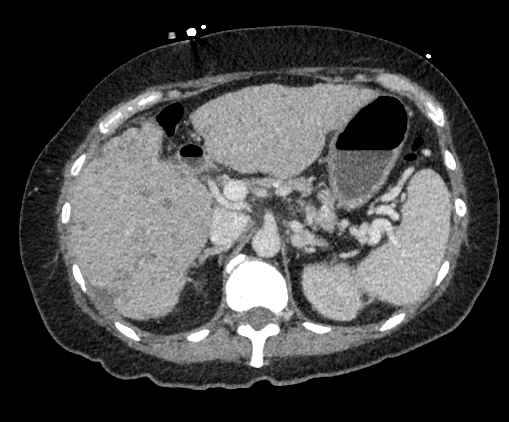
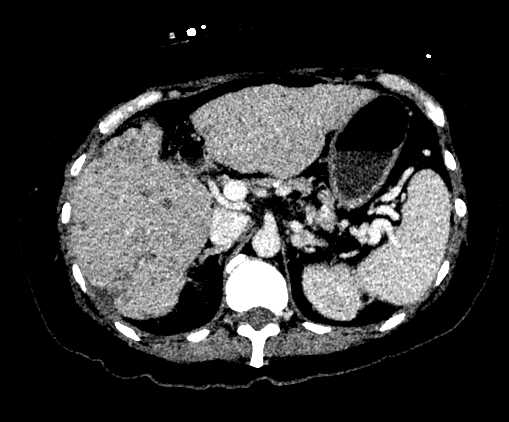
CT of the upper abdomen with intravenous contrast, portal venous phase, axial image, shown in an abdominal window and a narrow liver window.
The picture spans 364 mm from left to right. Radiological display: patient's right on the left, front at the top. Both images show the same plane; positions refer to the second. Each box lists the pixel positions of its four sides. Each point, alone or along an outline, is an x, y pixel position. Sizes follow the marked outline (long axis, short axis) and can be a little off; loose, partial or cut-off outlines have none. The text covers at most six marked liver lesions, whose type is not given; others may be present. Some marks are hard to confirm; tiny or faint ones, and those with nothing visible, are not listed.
At least three marked liver lesions are seen on this slice. (1) Hypoattenuating lesion in the right lobe, at (141, 260). (2) Hypoattenuating lesion, 7 mm, in the right lobe, within left=164, top=199, right=171, bottom=208. (3) Hypoattenuating lesion, 6 mm, in the right liver lobe, within left=80, top=221, right=86, bottom=229. Lesions 2 and 3 are too small to characterize. Lesion 1 measures about 65 HU against about 95 HU in the liver around it.